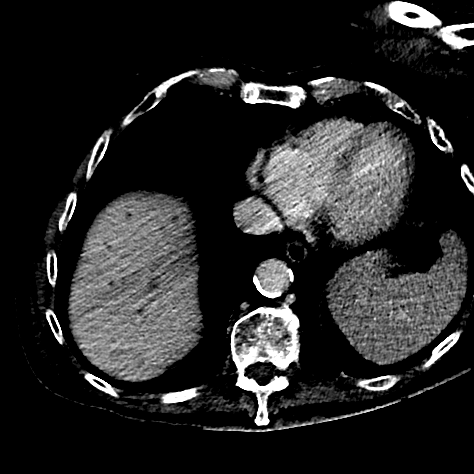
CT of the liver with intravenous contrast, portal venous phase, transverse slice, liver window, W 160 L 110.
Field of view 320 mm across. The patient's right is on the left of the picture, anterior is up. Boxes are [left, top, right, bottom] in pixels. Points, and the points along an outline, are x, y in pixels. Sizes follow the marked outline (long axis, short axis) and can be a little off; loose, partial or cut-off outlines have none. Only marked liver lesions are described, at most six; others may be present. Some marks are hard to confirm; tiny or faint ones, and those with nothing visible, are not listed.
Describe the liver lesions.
This slice shows at least two marked liver lesions. (1) 0.4 cm hypoattenuating focal lesion in the right hepatic lobe, within [149, 283, 155, 288]. (2) 0.3 cm hypoattenuating focal lesion in the right liver lobe, within [127, 213, 130, 217]. At this size, both are too small to characterize.